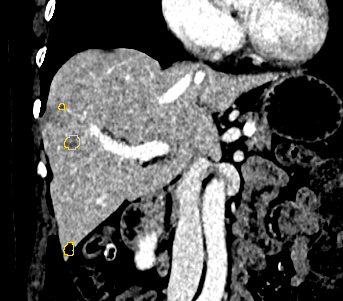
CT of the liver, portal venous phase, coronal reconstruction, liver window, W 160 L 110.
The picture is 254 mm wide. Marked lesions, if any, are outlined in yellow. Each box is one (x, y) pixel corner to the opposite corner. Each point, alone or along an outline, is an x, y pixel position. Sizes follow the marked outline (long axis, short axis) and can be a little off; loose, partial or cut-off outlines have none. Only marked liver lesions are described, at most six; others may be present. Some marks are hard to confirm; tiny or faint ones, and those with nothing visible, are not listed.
Three focal liver lesions are marked on this plane. (1) Round hypoattenuating lesion, 1.1 x 0.9 cm, in the right liver lobe, at (72, 142). (2) Hypoattenuating lesion, 0.9 x 0.6 cm, in the right hepatic lobe, at (68, 249). (3) Hypoattenuating lesion, 0.4 cm, in the right lobe, at (61, 106). At this size, lesion 3 is too small to characterize. Lesion 1 measures about 95 HU against about 130 HU in the liver around it.